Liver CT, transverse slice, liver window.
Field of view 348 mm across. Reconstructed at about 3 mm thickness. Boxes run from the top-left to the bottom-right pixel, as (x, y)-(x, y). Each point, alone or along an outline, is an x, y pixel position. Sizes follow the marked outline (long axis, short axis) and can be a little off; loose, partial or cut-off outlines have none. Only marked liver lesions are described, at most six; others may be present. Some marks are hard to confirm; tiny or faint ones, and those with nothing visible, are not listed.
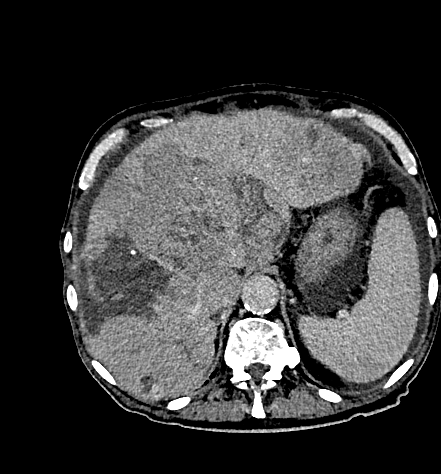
On this image: Four focal liver lesions are marked on this slice. (1) Large heterogeneous lesion mainly in the right lobe, at (153, 340). (2) Large heterogeneous lesion in the liver, at (222, 199). (3) Hypoattenuating focal lesion, in the left lobe, at (312, 132). (4) Hypoattenuating focal lesion in the liver, at (215, 315). It is larger on the slices below. Lesion 1's attenuation is heterogeneous, from about 20 to 80 HU.
Conclusion: Multiple liver lesions in both lobes.